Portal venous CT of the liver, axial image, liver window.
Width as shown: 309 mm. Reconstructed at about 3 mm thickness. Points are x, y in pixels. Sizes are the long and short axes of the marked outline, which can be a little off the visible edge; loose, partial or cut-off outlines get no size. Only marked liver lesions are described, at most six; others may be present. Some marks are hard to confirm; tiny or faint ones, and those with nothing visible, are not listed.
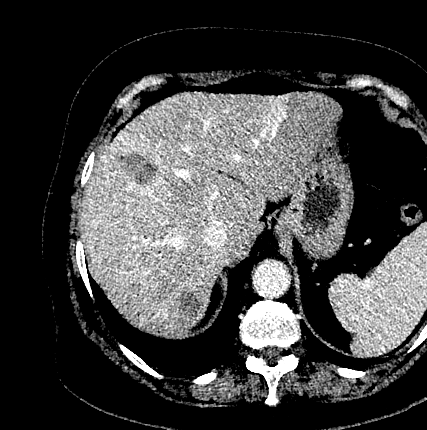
{"findings": "Two marked liver lesions are seen on this slice. (1) 30 by 19 mm hypoattenuating, poorly enhancing mass lesion mostly in the right hepatic lobe, at (140, 168). (2) Hypoattenuating lesion, 20 by 17 mm, in the right liver lobe, posteriorly, at (190, 303).", "appearance": "Lesion 1's attenuation is about 50 HU; the adjacent liver is about 85 HU.", "impression": "Two liver lesions in the right lobe, the largest 3.0 cm on this slice."}